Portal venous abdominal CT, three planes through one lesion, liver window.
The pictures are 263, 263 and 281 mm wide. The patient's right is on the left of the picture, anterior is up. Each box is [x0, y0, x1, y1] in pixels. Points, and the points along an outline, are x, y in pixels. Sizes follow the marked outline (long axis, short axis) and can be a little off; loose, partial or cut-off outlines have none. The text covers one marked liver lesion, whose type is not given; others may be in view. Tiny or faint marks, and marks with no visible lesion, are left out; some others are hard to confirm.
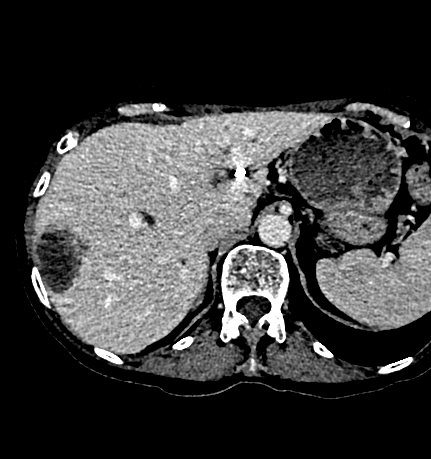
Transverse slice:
This slice shows a hypoattenuating, poorly enhancing mass lesion in the right hepatic lobe, about 40 by 32 mm. It measures about 35 HU against about 100 HU in the liver around it. Its outline runs through 50,227 67,229 77,238 82,240 87,246 81,257 81,263 77,274 71,284 62,291 53,291 45,286 36,260 36,251 34,249 35,241 38,236.
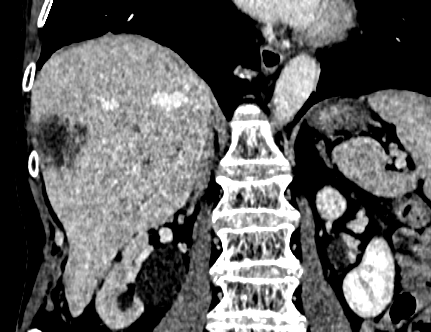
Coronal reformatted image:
34 by 33 mm. Its outline runs through 46,115 63,116 71,123 81,124 86,129 86,138 80,147 76,158 68,166 47,167 39,158 38,149 41,144 36,140 33,131 34,126 39,119.
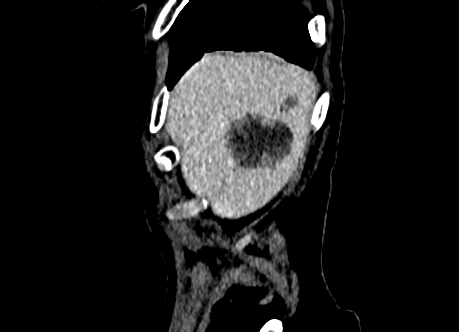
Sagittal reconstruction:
40 by 33 mm. Its outline runs through 246,115 257,115 267,121 280,121 285,124 291,132 289,151 274,166 242,167 239,166 233,158 227,141 230,124 232,121.
Summary: The lesion spans 34 mm transverse, 40 mm anteroposterior and 33 mm craniocaudal, volume about 21 mL.